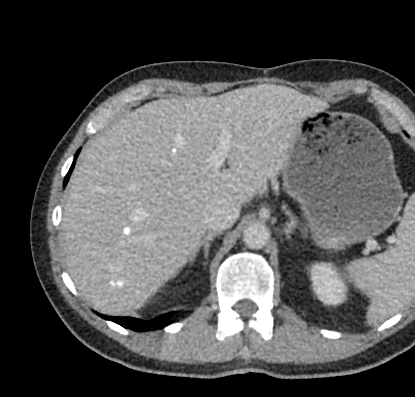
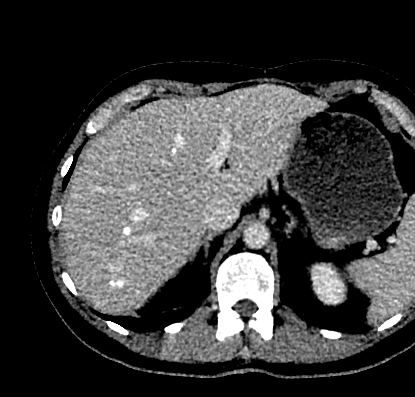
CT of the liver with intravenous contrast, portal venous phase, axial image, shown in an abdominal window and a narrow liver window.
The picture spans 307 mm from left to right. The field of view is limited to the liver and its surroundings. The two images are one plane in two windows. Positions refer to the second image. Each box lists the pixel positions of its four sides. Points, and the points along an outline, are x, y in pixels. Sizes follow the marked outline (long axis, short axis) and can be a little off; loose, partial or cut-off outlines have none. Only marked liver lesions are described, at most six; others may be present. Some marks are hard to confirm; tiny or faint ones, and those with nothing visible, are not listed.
- Findings: There is a hyperattenuating lesion in the right lobe, toward the back. It is larger on the slices below.
- Position: It lies at (116, 282).
- Impression: Hyperattenuating lesion in the right lobe.